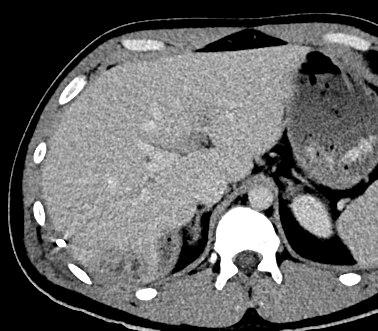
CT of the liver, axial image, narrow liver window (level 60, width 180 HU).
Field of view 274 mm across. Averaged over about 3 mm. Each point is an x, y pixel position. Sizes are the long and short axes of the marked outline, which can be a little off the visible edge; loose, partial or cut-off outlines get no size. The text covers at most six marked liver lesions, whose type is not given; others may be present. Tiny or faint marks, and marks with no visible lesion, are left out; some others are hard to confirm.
Findings: This slice shows two marked liver lesions. (1) Ovoid hypoattenuating mass lesion, 3.3 x 2.0 cm, in the right lobe, toward the back, subcapsular, at (168, 242). (2) Slightly hypoattenuating mass, in the right liver lobe, toward the back, at (118, 262). Lesion 1 measures about 55 HU against about 80 HU in the liver around it.
Conclusion: Two liver lesions in the right lobe on this slice.